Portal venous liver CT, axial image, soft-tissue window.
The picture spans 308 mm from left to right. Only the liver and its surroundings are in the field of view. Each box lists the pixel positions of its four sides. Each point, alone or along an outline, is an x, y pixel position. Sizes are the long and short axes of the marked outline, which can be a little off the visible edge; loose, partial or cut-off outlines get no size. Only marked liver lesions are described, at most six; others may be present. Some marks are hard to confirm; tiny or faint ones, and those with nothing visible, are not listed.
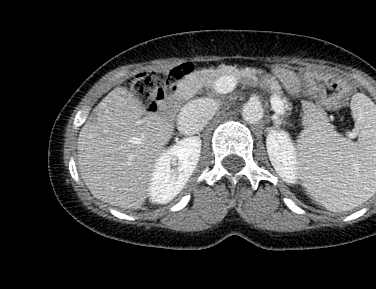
- Findings: This slice shows a hypoattenuating lesion in the right liver lobe.
- Position: It lies at (94, 116).
- Impression: Hypoattenuating lesion in the right liver lobe on this slice.